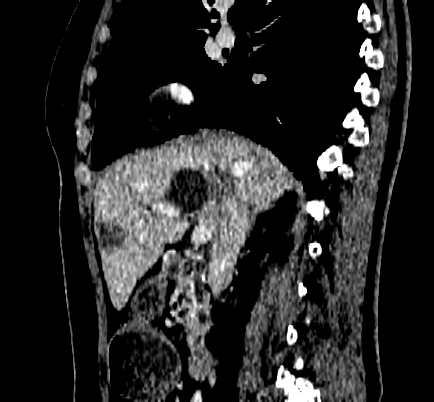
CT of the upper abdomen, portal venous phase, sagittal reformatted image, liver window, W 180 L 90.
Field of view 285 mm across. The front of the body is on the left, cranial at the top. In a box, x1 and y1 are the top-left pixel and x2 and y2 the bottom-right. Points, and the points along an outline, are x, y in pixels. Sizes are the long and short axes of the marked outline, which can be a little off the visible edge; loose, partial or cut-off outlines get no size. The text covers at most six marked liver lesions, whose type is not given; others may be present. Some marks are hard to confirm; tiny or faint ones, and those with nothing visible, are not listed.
- Findings: Two focal liver lesions are marked on this plane. (1) Hypoattenuating mass, in the liver, at (190, 191). (2) Rounded hypoattenuating, poorly enhancing lesion, 2.2 x 1.9 cm, in the left liver lobe, within x1=96 y1=223 x2=124 y2=255.
- Appearance: Lesion 1 measures about 25 HU against about 105 HU in the liver around it. It enhances only in part.
- Impression: Multiple liver lesions.